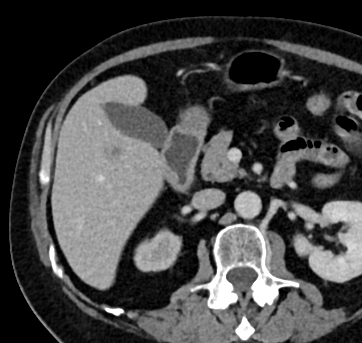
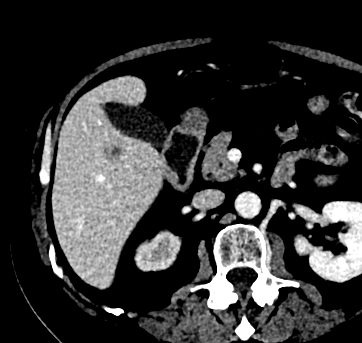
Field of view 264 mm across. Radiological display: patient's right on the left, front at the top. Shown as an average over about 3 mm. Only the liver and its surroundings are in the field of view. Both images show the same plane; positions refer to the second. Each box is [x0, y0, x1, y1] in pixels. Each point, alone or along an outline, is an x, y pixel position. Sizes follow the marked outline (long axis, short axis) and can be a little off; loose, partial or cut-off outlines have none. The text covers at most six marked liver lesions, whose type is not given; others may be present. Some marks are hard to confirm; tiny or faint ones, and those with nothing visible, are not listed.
Liver CT with intravenous contrast, portal venous phase, axial image, shown in an abdominal window and a narrow liver window.
{"findings": "This slice shows a hypoattenuating lesion in the right liver lobe, about 16 x 14 mm.", "appearance": "Its attenuation is about 80 HU; the adjacent liver is about 105 HU.", "position": "Its bounding box is [103, 141, 123, 160].", "impression": "Hypoattenuating lesion in the right liver lobe, 1.6 cm on this slice."}